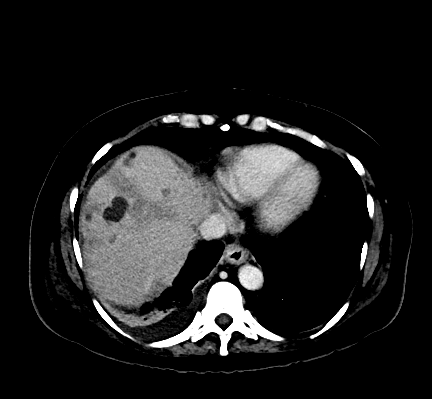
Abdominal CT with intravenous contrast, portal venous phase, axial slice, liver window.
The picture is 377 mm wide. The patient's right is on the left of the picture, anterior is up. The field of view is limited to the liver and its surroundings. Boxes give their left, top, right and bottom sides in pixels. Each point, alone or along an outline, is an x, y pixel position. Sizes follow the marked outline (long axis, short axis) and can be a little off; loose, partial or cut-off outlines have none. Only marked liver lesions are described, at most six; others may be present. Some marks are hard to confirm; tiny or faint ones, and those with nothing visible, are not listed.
On this image: This slice shows four marked liver lesions. (1) Hypoattenuating focal lesion in the right liver lobe, at (119, 206). It is larger on the slices below. (2) 14 by 6 mm hypoattenuating lesion in the liver, outline (131, 152) (134, 152) (135, 156) (130, 159) (130, 164) (126, 165) (124, 162) (129, 157) (129, 154). (3) Hypoattenuating lesion, 7 mm, in the liver, within left=162, top=189, right=169, bottom=195. (4) Hypoattenuating focal lesion, 6 mm, in the right lobe, within left=85, top=213, right=91, bottom=219. Lesions 3 and 4 are too small to characterize. Lesion 1's attenuation is about 10 HU; the adjacent liver is about 75 HU. Its margin is well defined.
IMPRESSION: Multiple liver lesions. All are hypoattenuating to the liver.